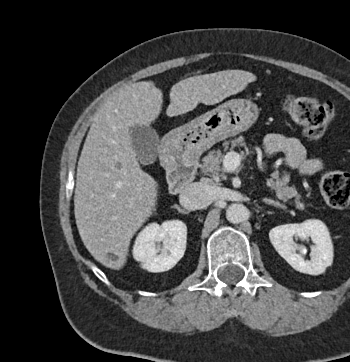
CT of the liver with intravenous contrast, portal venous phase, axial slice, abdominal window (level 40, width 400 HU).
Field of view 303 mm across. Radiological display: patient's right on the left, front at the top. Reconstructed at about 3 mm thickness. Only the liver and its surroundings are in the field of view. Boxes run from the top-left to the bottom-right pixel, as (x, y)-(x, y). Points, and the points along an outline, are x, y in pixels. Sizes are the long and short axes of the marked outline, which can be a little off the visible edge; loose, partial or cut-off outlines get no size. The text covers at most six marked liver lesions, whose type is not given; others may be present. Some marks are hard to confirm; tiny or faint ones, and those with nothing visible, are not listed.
On this image: This slice shows two marked liver lesions. (1) Hypoattenuating focal lesion, 11 x 9 mm, in the right hepatic lobe, toward the back, within (106, 252)-(118, 261). (2) 6 mm hypoattenuating lesion in the right lobe, within (115, 162)-(121, 168). Lesion 2 is too small to characterize. Lesion 1's attenuation is about 15 HU; the adjacent liver is about 80 HU. It is well defined.
Impression: Multiple liver lesions in the right lobe, up to 1.1 cm here.